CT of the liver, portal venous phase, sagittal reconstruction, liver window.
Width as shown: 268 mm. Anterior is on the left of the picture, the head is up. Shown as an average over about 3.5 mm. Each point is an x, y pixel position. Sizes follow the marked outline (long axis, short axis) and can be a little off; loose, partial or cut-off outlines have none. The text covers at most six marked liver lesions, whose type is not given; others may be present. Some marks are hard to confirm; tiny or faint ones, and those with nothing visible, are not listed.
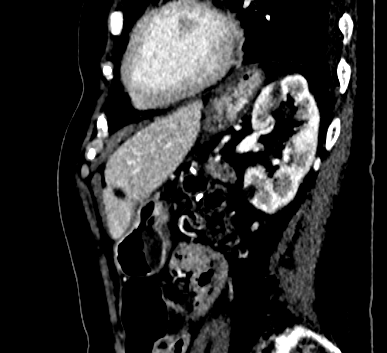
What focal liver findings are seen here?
Oval hypoattenuating focal lesion in the left hepatic lobe, about 10 x 8 mm.
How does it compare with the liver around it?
It is hypoattenuating to the liver parenchyma by about 90 HU (20 versus 110 HU). It is well circumscribed.
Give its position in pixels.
Position: (119, 193).